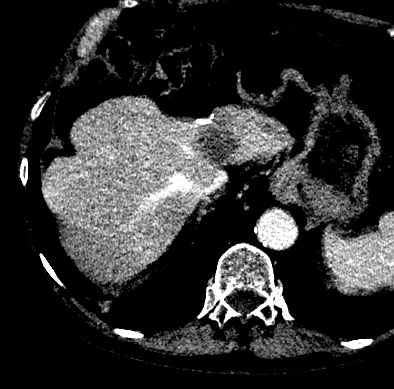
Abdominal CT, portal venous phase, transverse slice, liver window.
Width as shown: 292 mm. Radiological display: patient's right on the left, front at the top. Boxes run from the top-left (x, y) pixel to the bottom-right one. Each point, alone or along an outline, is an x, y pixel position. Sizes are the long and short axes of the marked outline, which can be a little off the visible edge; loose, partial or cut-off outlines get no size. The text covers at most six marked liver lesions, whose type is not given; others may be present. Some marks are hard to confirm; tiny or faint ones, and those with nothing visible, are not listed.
FINDINGS: Rounded poorly enhancing, hypoattenuating lesion mostly in the left hepatic lobe, about 34 x 31 mm. Its attenuation is about 60 HU; the adjacent liver is about 105 HU. Position: (197, 119) to (238, 164).
Conclusion: Rounded poorly enhancing, hypoattenuating lesion mostly in the left hepatic lobe, 3.4 cm on this slice.